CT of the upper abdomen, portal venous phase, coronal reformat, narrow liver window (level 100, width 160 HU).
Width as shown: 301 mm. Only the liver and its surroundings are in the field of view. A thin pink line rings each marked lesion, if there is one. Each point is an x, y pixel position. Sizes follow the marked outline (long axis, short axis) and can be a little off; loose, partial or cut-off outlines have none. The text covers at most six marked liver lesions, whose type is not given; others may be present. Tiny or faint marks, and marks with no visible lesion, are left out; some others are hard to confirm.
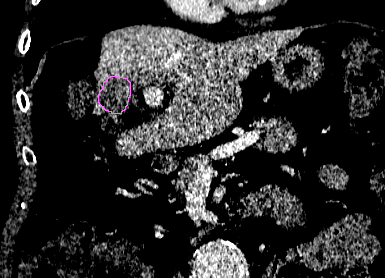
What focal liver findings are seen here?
This plane shows a rounded hypoattenuating focal lesion in the liver, about 29 by 25 mm.
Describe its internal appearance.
Its attenuation is about 65 HU; the adjacent liver is about 95 HU.